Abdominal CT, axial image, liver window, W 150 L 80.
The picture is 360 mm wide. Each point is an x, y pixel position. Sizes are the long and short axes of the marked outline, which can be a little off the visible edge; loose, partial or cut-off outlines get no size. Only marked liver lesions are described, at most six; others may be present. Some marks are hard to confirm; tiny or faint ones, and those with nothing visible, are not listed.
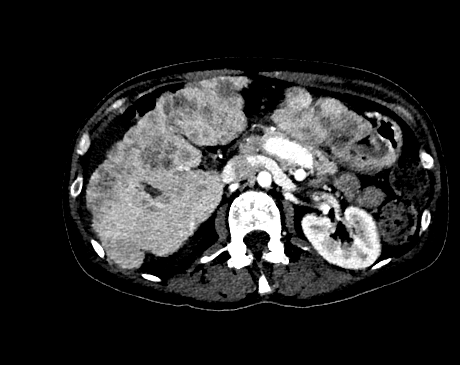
Findings: There are at least six marked areas on this slice; they are parts of at least three liver lesions. (1a) Large slightly hypoattenuating part, mainly in the right lobe, at (156, 152). (1b) Lobulated heterogeneous part in the liver, at (214, 123). (2) Hypoattenuating lesion, in the left liver lobe, at (339, 130). It is larger on the slices above. (1c) Hypoattenuating part in the right liver lobe, at (104, 183). (1d) Part, in the right hepatic lobe, at (164, 196). (3) 17 x 13 mm hypoattenuating lesion in the left lobe, at (225, 91). Part 1a's attenuation is about 85 HU; the adjacent liver is about 100 HU. It may consist of adjoining lesions.
Conclusion: Multiple liver lesions in both lobes.